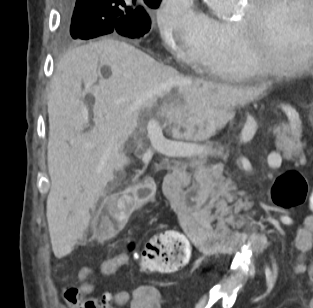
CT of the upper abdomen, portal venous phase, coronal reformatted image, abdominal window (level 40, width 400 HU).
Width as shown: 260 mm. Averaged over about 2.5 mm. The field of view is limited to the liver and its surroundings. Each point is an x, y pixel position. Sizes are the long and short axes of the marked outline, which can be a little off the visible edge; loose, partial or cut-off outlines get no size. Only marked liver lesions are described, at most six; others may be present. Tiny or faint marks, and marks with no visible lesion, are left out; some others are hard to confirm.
On this image: There is an ovoid hypoattenuating focal lesion in the right hepatic lobe, measuring about 12 x 9 mm. Its attenuation is about 5 HU; the adjacent liver is about 100 HU. It is well defined. Position: (106, 72).
IMPRESSION: Ovoid hypoattenuating focal lesion, 1.2 cm, in the right hepatic lobe.